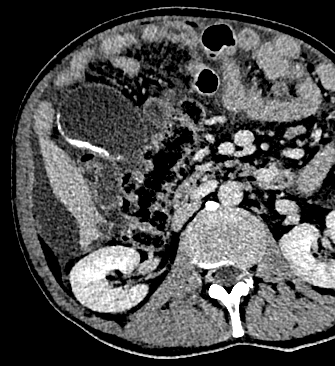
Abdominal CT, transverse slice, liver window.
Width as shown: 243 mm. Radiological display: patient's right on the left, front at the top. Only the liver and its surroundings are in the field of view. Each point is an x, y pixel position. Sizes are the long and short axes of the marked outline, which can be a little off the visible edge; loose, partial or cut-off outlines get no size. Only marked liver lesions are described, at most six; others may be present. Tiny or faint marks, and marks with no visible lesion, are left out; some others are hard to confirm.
An oval hypoattenuating focal lesion is seen in the right hepatic lobe; it measures about 1.2 x 0.9 cm on this slice. It measures about 20 HU against about 65 HU in the liver around it. Location on the image: (104, 229).